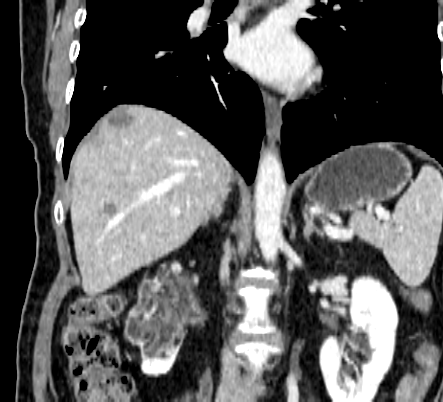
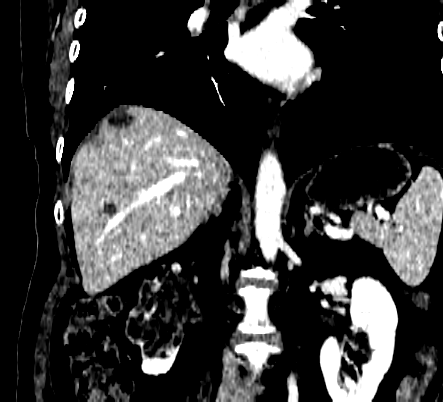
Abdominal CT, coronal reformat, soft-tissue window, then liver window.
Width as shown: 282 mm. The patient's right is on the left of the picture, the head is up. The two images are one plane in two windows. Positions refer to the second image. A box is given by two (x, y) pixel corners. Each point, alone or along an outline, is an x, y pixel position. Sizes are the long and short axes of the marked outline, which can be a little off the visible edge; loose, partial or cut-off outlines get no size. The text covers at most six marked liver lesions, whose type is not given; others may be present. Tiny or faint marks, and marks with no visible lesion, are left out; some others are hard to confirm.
Findings: Two focal liver lesions are marked on this plane. (1) Hypoattenuating lesion, 16 by 12 mm, in the right liver lobe, abutting the liver capsule, outline (115, 110) (126, 110) (127, 113) (130, 113) (132, 121) (127, 128) (113, 128) (113, 126) (110, 125) (108, 119) (111, 113) (114, 113). (2) Hypoattenuating lesion in the right liver lobe, at (110, 210). Lesion 1's attenuation is about 55 HU; the adjacent liver is about 130 HU.
IMPRESSION: Two liver lesions in the right lobe on this plane.